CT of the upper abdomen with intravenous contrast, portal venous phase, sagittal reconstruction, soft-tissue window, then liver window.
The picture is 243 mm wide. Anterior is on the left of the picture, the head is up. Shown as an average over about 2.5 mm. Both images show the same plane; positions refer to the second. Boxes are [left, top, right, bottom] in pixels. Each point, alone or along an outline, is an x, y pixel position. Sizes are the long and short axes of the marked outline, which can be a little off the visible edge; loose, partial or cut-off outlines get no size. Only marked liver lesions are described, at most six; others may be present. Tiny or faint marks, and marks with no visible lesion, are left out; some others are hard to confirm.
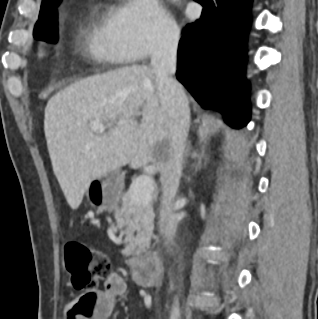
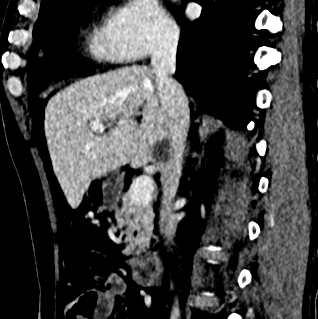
There is a round hypoattenuating, poorly enhancing focal lesion in the liver, measuring about 21 x 18 mm. Its attenuation is about 45 HU; the adjacent liver is about 100 HU. Its bounding box is [151, 138, 172, 162].